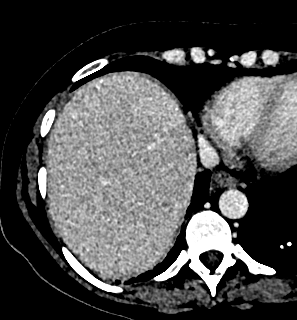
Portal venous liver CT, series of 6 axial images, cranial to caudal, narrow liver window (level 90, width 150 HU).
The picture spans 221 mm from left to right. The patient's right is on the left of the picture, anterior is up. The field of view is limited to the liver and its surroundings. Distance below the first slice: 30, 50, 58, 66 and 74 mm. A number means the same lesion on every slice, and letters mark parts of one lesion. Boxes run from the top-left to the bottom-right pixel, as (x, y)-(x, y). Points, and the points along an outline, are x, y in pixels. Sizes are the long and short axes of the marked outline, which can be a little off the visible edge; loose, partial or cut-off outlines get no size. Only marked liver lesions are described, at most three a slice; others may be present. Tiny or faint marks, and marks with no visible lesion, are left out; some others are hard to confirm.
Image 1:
(1) This slice shows a hypoattenuating lesion in the liver, about 3 mm. At this size it is too small to characterize. Position: (164, 203)-(167, 206).
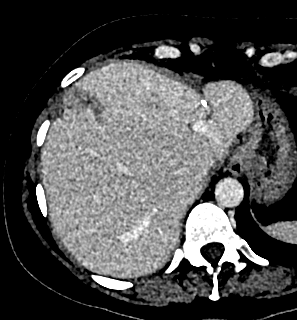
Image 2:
(2) There is a hypoattenuating lesion in the right lobe, toward the front. This slice passes near its upper end. It is hypoattenuating to the liver parenchyma by about 35 HU (75 versus 110 HU). Position: (81, 99).
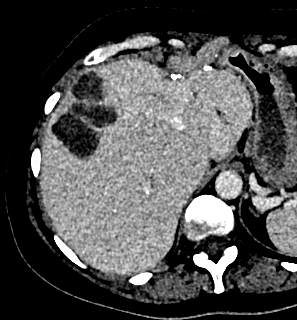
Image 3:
(2) There is a lobulated hypoattenuating mass in the right lobe, measuring about 64 x 39 mm overall. It is hypoattenuating to the liver parenchyma by about 75 HU (35 versus 110 HU). It is partially enhancing, ranging from about 15 to 80 HU. Position: (52, 72)-(116, 156).
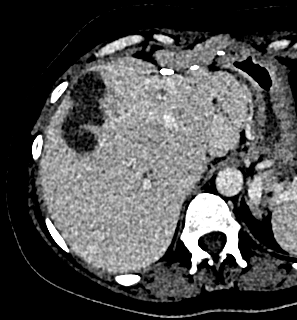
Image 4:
(2) This slice shows a hypoattenuating mass in the right hepatic lobe, about 62 x 29 mm. It measures about 35 HU against about 105 HU in the liver around it. It enhances only in part, measuring from about 20 to 75 HU. It lies within (61, 71)-(109, 153).
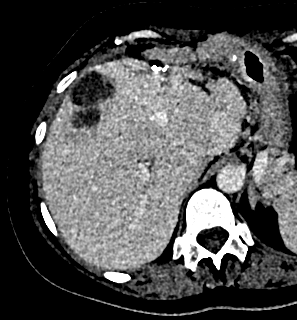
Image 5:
(2) This slice shows a hypoattenuating lesion in the right lobe, toward the front, about 45 x 30 mm. It measures about 35 HU against about 105 HU in the liver around it. It is well circumscribed. Position: (70, 72)-(114, 129).
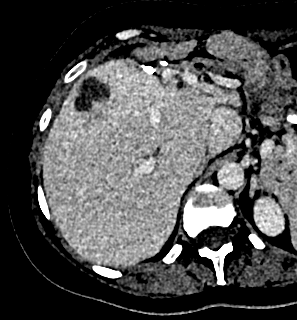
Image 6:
(2) An ovoid hypoattenuating lesion is seen in the right liver lobe, toward the front. This slice passes near its lower end. It is hypoattenuating to the liver parenchyma by about 75 HU (35 versus 110 HU). It is well circumscribed. Position: (91, 91).
IMPRESSION: Two liver lesions are marked in the scan.